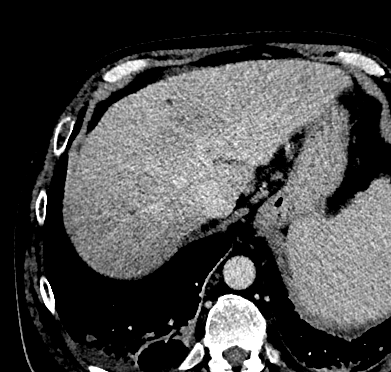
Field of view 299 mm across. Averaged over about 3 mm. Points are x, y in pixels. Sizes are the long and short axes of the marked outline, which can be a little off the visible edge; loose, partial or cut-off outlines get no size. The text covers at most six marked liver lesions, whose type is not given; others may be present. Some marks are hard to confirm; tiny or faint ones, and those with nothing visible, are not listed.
Liver CT, axial slice, liver window.
On this image: Hypoattenuating focal lesion in the left liver lobe, about 0.4 cm. At this size it is too small to characterize. It lies at (169, 101).
IMPRESSION: Hypoattenuating focal lesion in the left liver lobe, 4 mm on this slice.